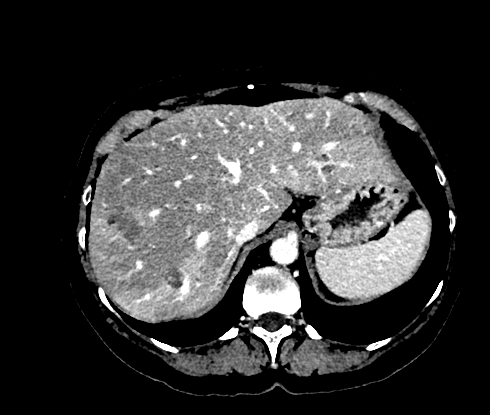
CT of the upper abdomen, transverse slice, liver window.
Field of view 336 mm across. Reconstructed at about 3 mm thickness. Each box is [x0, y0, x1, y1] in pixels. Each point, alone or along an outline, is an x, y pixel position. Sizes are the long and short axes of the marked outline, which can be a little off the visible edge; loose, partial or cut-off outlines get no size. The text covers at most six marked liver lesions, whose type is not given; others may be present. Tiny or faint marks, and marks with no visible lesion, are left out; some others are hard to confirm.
Three focal liver lesions are marked on this slice. (1) 23 x 12 mm oval hypoattenuating focal lesion in the right liver lobe, within [109, 213, 140, 239]. (2) Hypoattenuating lesion in the right liver lobe, posteriorly, at (175, 278). This slice passes near its upper end. (3) Hypoattenuating lesion in the left hepatic lobe, at (326, 167). This slice passes near its upper end. Lesion 1 is hypoattenuating to the liver parenchyma by about 25 HU (65 versus 90 HU).